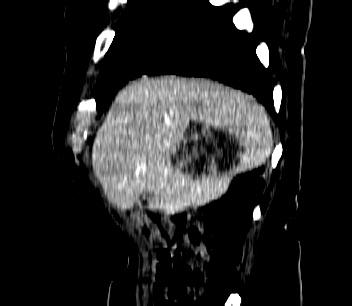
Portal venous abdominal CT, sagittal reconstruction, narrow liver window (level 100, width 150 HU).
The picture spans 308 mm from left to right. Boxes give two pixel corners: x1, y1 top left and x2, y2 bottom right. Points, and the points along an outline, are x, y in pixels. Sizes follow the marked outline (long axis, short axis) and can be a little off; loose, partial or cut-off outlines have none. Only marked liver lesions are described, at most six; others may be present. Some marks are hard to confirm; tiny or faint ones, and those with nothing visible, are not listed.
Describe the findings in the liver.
This plane shows a hypoattenuating lesion in the right lobe, about 65 by 52 mm.
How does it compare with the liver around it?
It is hypoattenuating to the liver parenchyma by about 65 HU (55 versus 120 HU). It enhances only in part, measuring from about 25 to 90 HU.
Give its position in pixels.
Location on the image: x1=170 y1=120 x2=242 y2=179.